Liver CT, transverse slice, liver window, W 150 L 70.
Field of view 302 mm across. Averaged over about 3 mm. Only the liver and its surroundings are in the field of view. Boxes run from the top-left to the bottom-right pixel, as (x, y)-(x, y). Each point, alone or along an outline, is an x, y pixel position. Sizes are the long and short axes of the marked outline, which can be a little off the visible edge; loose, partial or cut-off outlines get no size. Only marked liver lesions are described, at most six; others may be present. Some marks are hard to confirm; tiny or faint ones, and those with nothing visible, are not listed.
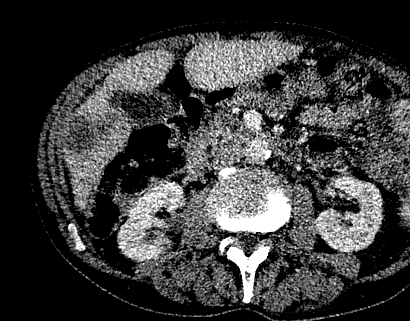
- Findings: Hypoattenuating lesion in the right hepatic lobe. This slice passes near its lower end.
- Appearance: It measures about 45 HU against about 75 HU in the liver around it.
- Position: (79, 135).
- Impression: Hypoattenuating lesion in the right hepatic lobe.